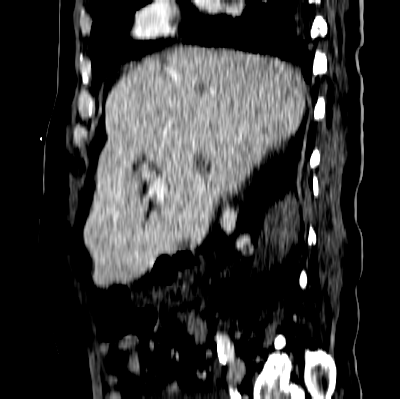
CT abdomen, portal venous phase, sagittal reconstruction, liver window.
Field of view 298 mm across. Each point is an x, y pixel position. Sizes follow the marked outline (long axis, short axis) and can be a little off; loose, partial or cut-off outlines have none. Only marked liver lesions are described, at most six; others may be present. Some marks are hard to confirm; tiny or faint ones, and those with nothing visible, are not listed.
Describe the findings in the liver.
This plane shows at least three marked liver lesions. (1) Oval hypoattenuating lesion, 18 by 13 mm, in the liver, at (201, 161). (2) Round poorly enhancing, hypoattenuating lesion, 11 by 9 mm, in the liver, subcapsular, at (184, 244). (3) Hypoattenuating lesion, 9 mm, in the liver, at (199, 89). Lesion 3 is too small to characterize.
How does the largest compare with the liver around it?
Lesion 1's attenuation is about 60 HU; the adjacent liver is about 100 HU.